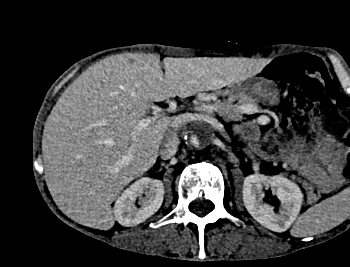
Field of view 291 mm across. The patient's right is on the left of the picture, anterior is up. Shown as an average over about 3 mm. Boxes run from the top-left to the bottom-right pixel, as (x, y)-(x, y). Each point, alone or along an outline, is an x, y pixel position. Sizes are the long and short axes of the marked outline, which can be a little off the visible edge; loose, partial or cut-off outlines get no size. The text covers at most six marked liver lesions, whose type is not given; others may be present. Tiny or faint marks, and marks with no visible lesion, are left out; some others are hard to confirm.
Liver CT, axial slice, liver window, W 150 L 90.
On this image: There is a hypoattenuating lesion in the liver, measuring about 4 mm. It is too small to characterize. Position: (129, 59)-(133, 62).
IMPRESSION: Hypoattenuating lesion in the liver, up to 4 mm here.